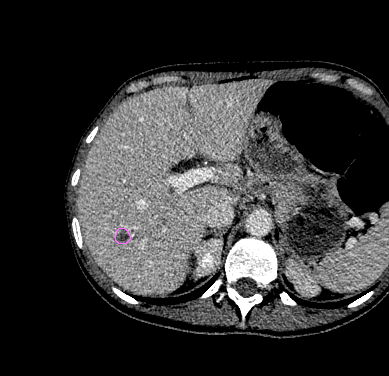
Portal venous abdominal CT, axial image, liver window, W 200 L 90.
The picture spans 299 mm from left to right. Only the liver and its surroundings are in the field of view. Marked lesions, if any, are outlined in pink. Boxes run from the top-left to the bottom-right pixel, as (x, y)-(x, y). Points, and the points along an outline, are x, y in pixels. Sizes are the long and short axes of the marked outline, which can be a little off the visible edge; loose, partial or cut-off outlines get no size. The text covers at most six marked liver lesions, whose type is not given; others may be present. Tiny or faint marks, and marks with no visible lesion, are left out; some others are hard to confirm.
Round hypoattenuating, poorly enhancing lesion in the right liver lobe, toward the back, about 11 x 10 mm. Its attenuation is about 50 HU; the adjacent liver is about 105 HU.